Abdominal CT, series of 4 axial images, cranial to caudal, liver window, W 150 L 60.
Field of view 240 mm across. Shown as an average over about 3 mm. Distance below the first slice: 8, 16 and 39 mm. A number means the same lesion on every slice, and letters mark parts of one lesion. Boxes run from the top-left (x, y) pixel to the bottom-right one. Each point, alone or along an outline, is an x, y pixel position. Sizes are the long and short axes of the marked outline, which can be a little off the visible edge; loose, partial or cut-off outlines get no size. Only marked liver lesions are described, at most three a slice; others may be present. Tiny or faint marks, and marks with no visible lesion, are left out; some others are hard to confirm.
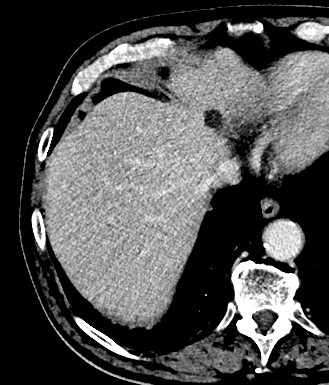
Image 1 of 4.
(1) A rounded hypoattenuating lesion is seen in the left hepatic lobe; it measures about 13 by 12 mm on this slice. It measures about 5 HU against about 80 HU in the liver around it. It is well circumscribed. Location on the image: (205, 110) to (220, 126).
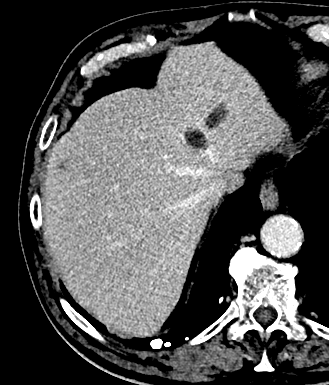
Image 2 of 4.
This slice shows three marked liver lesions. (1) 19 by 12 mm oval hypoattenuating focal lesion in the left liver lobe, within (205, 105) to (226, 127). (2) Ovoid hypoattenuating focal lesion, 18 by 13 mm, in the liver, within (185, 130) to (205, 148). (3) Hypoattenuating focal lesion, in the right hepatic lobe, at (62, 165). It is larger on the slices below. Lesion 1's attenuation is about 25 HU; the adjacent liver is about 85 HU. It is well circumscribed.
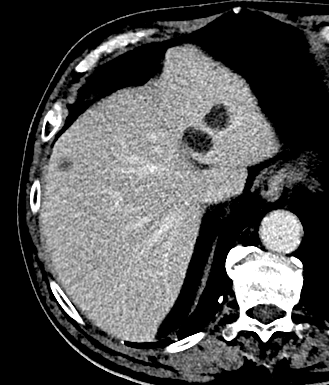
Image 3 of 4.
Three focal liver lesions are marked on this slice. (2) Hypoattenuating lesion, 23 by 16 mm, in the liver, within (183, 128) to (212, 152). (1) Rounded hypoattenuating focal lesion, 20 by 19 mm, mainly in the left lobe, within (204, 104) to (229, 129). (3) Hypoattenuating focal lesion, 9 mm, in the right hepatic lobe, within (59, 159) to (70, 169). Lesion 2 is hypoattenuating to the liver parenchyma by about 70 HU (10 versus 80 HU). It is well defined.
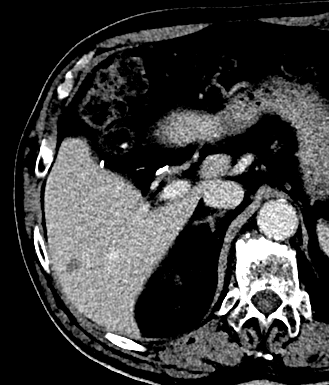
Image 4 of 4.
(4) Ovoid hypoattenuating lesion in the right hepatic lobe, posteriorly, about 12 by 9 mm. It measures about 55 HU against about 85 HU in the liver around it. It lies within (66, 259) to (80, 272).
Summary: The scan holds four marked liver lesions in both lobes. The largest by volume is 1.9 x 2.0 x 2.9 cm in extent (transverse x anteroposterior x craniocaudal), about 5 mL. Together the marked lesions hold about 9.9 mL.